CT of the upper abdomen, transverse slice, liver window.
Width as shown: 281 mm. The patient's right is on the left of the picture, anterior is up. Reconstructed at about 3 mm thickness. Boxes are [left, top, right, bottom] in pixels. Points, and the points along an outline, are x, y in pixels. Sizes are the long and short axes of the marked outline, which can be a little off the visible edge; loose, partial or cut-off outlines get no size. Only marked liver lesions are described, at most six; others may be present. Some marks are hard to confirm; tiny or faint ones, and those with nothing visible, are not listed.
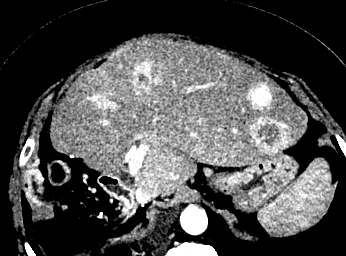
- Findings: Three marked liver lesions are seen on this slice. (1) 27 x 22 mm heterogeneous focal lesion in the liver, outline 261,122 280,124 285,131 285,139 274,149 264,149 258,146 254,140 254,128 257,124. (2) 18 x 16 mm rounded hyperattenuating lesion in the liver, outline 254,90 268,91 269,102 264,107 255,107 252,105 251,94. (3) Faintly hypoattenuating focal lesion in the liver, at (143, 77).
- Appearance: Lesion 1's attenuation is heterogeneous, from about 45 to 115 HU.
- Impression: Three liver lesions on this slice.